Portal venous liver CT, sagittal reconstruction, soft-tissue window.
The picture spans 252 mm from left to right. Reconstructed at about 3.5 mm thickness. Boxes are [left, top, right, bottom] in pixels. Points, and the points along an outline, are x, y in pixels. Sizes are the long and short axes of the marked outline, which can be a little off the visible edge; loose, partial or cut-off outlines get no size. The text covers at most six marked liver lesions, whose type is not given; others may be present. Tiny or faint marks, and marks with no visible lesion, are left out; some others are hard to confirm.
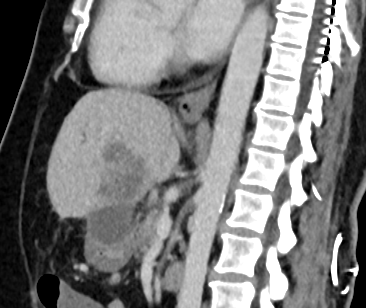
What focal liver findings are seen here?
There is a hypoattenuating, poorly enhancing lesion in the left hepatic lobe, measuring about 43 by 31 mm.
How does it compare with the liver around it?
Its attenuation is about 60 HU; the adjacent liver is about 110 HU.
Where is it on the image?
Its bounding box is [99, 143, 143, 203].